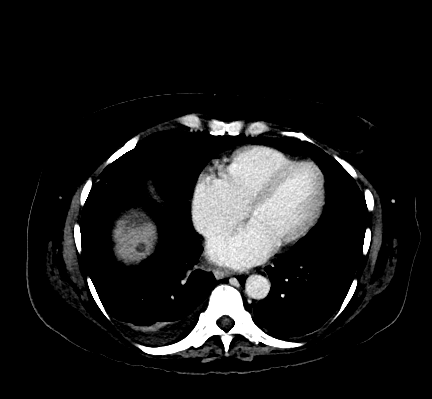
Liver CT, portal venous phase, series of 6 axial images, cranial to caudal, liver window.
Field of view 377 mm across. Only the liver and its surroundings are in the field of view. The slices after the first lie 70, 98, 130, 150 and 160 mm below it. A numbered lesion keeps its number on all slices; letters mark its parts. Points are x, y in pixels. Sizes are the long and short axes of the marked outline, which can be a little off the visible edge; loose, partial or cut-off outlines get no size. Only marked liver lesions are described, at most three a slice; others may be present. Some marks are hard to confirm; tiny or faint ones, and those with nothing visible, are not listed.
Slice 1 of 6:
(1) Hypoattenuating focal lesion in the right hepatic lobe, about 9 mm. It is too small to characterize. Position: (141, 247).
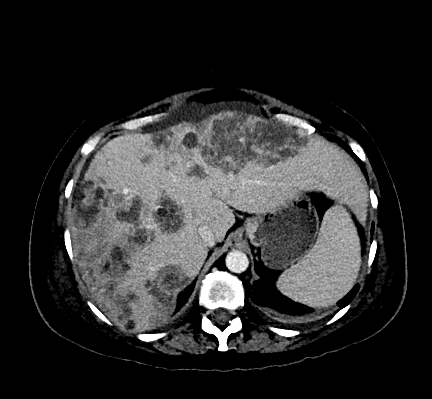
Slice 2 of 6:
This slice shows six marked areas, which belong to two liver lesions. (2a) Large hypoattenuating part, in the right hepatic lobe, at (103, 268). (2b) Large hypoattenuating, poorly enhancing part mostly in the left hepatic lobe, at (234, 138). (3) 44 x 32 mm poorly enhancing, hypoattenuating mass mainly in the right lobe, subcapsular, at (171, 280). Part 2a is hypoattenuating to the liver parenchyma by about 25 HU (50 versus 75 HU). Its outline is notched, as when neighboring lesions touch.
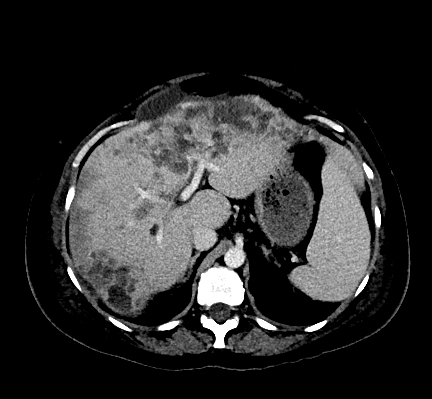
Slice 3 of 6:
This slice shows at least seven marked areas, which belong to at least three liver lesions. (2a) Large hypoattenuating part, mostly in the left hepatic lobe, at (167, 139). (2b) Poorly enhancing, hypoattenuating part, 60 x 36 mm, in the right liver lobe, posteriorly, at (102, 275). (2c) Hypoattenuating, poorly enhancing part, 23 x 12 mm, in the left liver lobe, at (221, 148). Part 2a is hypoattenuating to the liver parenchyma by about 30 HU (50 versus 80 HU). Its outline is notched, as when neighboring lesions touch.
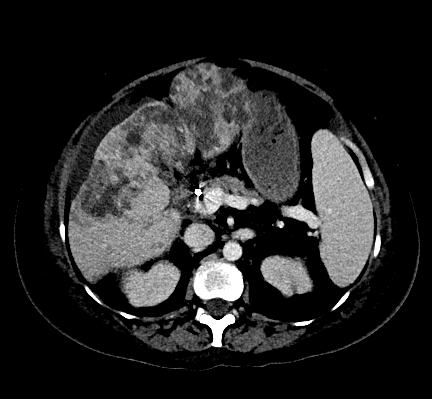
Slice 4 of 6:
One marked liver lesion appears as at least two separate parts on this slice. (2a) Large hypoattenuating part, mainly in the left lobe, at (175, 133). (2b) 63 x 54 mm round poorly enhancing, hypoattenuating part mostly in the right hepatic lobe, at (108, 191). Part 2a measures about 45 HU against about 70 HU in the liver around it. It could be a cluster of lesions or two adjacent lesions that have merged.
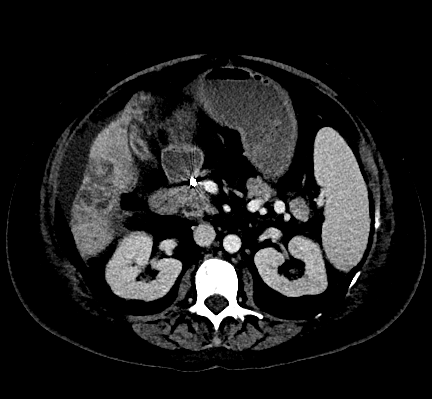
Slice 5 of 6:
(2) There is a large hypoattenuating mass in the right lobe. It is larger on the slices above. It is hypoattenuating to the liver parenchyma by about 20 HU (50 versus 70 HU). Location on the image: (99, 195).
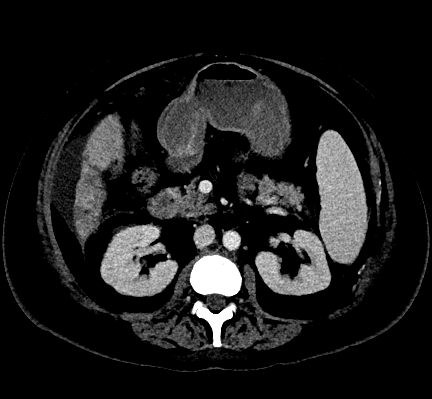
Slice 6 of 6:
This slice shows two marked areas that join into one lesion outside it. (2a) Lobulated slightly hypoattenuating part in the right lobe, at (90, 183). This slice passes near its lower end. (2b) Faintly hypoattenuating part, in the right hepatic lobe, at (84, 216). It is larger on the slices above. Part 2a is hypoattenuating to the liver parenchyma by about 10 HU (55 versus 65 HU). Its outline is notched, as when neighboring lesions touch.
Impression: Marked liver lesions in both lobes, with areas that join one another between slices.